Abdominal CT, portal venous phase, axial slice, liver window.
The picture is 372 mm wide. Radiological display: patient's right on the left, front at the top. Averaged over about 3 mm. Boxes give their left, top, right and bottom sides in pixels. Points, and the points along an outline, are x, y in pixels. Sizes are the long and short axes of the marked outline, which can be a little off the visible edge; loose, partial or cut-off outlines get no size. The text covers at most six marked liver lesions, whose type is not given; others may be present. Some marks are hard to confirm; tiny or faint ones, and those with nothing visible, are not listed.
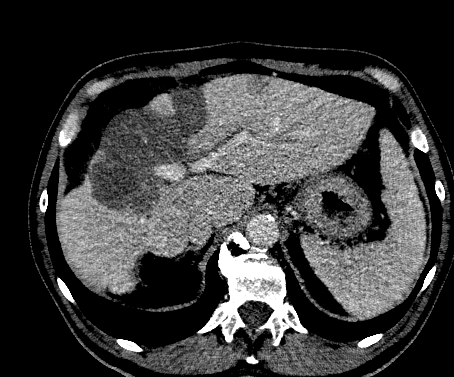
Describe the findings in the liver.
This slice shows two marked liver lesions. (1) Lobulated hypoattenuating, poorly enhancing lesion, 122 x 63 mm overall, mainly in the right lobe, outline (185, 90) (199, 93) (204, 102) (202, 124) (187, 139) (187, 161) (160, 163) (153, 168) (158, 197) (144, 212) (109, 208) (99, 202) (93, 196) (89, 176) (110, 123) (127, 111) (148, 109) (161, 116) (171, 115) (175, 111) (173, 98). (2) 18 x 15 mm hypoattenuating lesion in the left hepatic lobe, outline (252, 77) (262, 77) (266, 79) (268, 82) (267, 90) (260, 94) (251, 92) (248, 89) (248, 81).
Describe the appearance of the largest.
Lesion 1 measures about 45 HU against about 100 HU in the liver around it. It may consist of adjoining lesions.